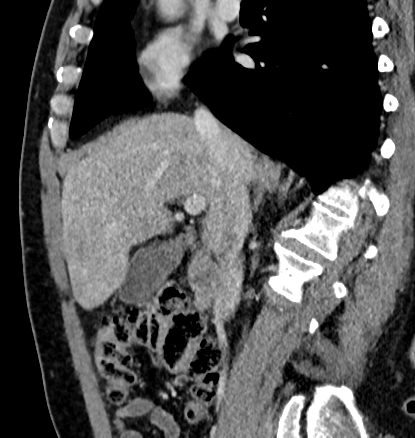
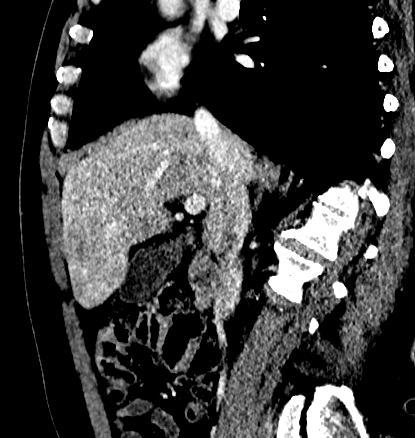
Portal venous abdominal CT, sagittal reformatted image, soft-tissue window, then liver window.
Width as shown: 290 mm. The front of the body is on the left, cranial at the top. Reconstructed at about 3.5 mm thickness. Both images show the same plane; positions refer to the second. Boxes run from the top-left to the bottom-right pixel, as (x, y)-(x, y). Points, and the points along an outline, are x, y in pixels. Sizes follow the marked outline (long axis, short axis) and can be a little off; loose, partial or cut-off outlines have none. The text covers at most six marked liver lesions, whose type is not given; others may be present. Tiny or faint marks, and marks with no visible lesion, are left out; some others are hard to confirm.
- Findings: Three marked liver lesions are seen on this plane. (1) Mildly hypoattenuating lesion in the left lobe, at (81, 239). (2) Mildly hypoattenuating lesion, in the left lobe, at (142, 226). (3) Mildly hypoattenuating focal lesion in the liver, at (181, 170). Only its margin lies in this plane.
- Appearance: Lesion 1 measures about 90 HU against about 100 HU in the liver around it.
- Impression: Three liver lesions on this plane. All are hypoattenuating to the liver.